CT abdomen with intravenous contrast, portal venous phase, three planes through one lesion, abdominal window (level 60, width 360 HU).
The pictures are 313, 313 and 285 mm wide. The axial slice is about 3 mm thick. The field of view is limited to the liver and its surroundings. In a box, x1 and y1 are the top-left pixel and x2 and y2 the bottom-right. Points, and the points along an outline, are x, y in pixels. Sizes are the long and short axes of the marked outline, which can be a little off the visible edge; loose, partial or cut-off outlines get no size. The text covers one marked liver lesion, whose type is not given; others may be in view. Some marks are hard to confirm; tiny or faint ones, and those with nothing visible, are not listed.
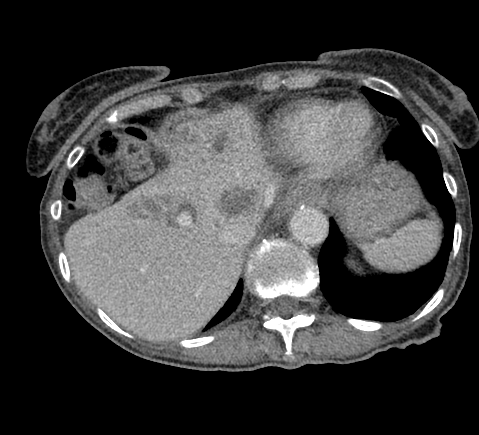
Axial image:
There is an oval hypoattenuating, poorly enhancing lesion in the liver, measuring about 28 by 20 mm. It measures about 50 HU against about 105 HU in the liver around it. Position: x1=219 y1=186 x2=260 y2=217.
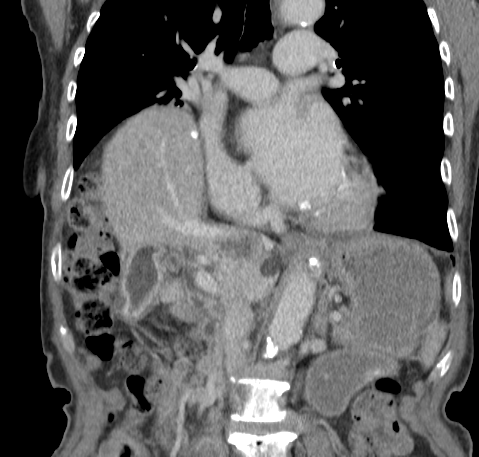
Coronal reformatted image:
Position: (238, 247).
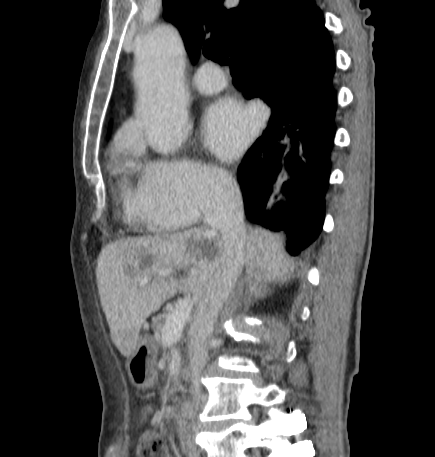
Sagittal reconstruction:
23 by 18 mm. It lies within x1=187 y1=234 x2=218 y2=260.
IMPRESSION: Oval hypoattenuating, poorly enhancing lesion in the liver.